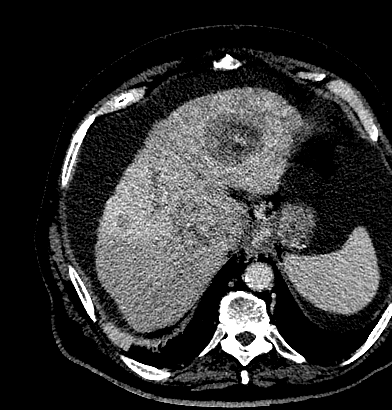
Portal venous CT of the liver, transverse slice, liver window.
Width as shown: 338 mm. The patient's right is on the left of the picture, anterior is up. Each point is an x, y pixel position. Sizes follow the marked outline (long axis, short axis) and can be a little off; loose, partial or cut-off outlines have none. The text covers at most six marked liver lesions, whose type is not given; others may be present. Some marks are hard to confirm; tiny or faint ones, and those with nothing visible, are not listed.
Three focal liver lesions are marked on this slice. (1) Large hypoattenuating mass, in the left liver lobe, at (231, 138). (2) Mildly hypoattenuating mass lesion, in the liver, at (184, 225). (3) 14 x 12 mm rounded mildly hypoattenuating lesion in the right lobe, at (124, 220). Lesion 1's attenuation is about 60 HU; the adjacent liver is about 90 HU.